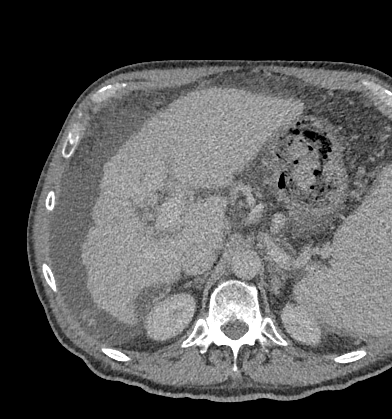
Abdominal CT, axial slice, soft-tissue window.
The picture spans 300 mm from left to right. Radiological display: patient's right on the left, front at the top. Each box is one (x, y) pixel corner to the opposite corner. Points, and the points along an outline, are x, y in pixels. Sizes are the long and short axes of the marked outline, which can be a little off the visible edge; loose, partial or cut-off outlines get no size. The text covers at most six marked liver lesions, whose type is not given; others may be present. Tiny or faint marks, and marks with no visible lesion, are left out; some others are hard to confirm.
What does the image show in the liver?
No focal liver lesion is marked on this slice.